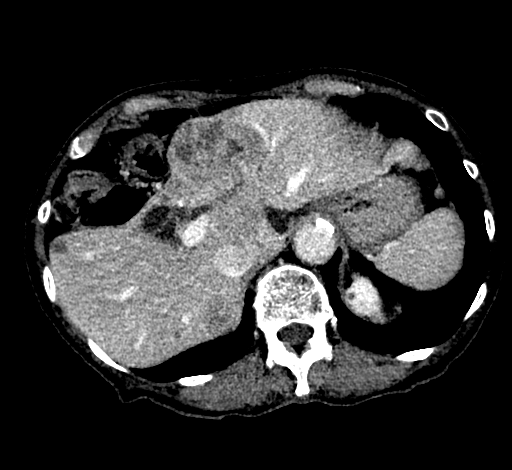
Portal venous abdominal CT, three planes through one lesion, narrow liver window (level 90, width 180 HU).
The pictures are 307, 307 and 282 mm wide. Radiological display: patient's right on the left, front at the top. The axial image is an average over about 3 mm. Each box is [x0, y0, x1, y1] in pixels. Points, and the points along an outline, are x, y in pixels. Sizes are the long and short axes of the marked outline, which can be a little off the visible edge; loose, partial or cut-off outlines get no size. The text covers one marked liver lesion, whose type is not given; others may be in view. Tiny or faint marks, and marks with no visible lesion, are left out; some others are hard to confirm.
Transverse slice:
This slice shows a slightly hypoattenuating mass lesion in the liver, about 56 by 43 mm. Its attenuation is about 90 HU; the adjacent liver is about 105 HU. It enhances unevenly, from about 55 to 110 HU. Its bounding box is [173, 118, 265, 188].
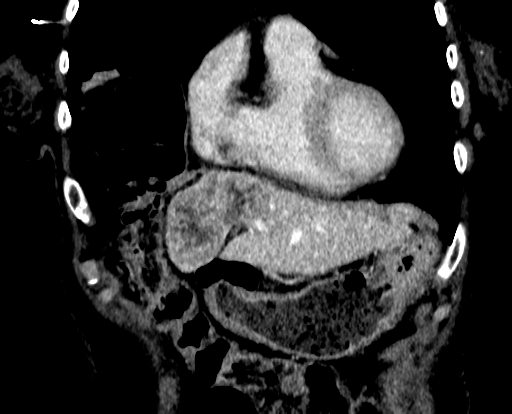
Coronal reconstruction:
68 by 39 mm. Location on the image: [171, 173, 268, 264].
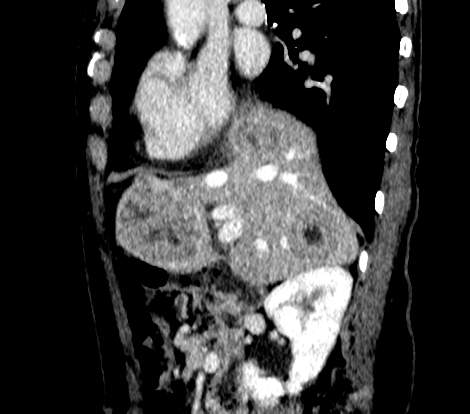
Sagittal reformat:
58 by 44 mm. Position: [118, 177, 198, 263].
Summary: The lesion spans 61 mm transverse, 50 mm anteroposterior and 57 mm craniocaudal, volume about 64 mL.